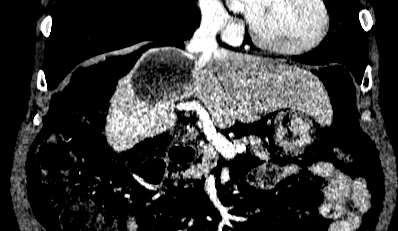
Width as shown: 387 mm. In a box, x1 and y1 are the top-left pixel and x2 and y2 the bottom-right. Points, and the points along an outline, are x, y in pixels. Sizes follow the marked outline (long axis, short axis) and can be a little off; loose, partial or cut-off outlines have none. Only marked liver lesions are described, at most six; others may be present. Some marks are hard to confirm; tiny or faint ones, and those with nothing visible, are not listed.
CT of the liver, portal venous phase, coronal reformat, liver window.
Findings: There is a hypoattenuating lesion in the liver, measuring about 6.5 x 5.2 cm. It measures about 35 HU against about 110 HU in the liver around it. It is partially enhancing, ranging from about 5 to 70 HU. Outline: 157,49 175,49 182,52 185,56 191,59 194,63 194,67 192,71 193,84 188,93 169,100 160,101 151,105 140,99 135,94 132,86 132,74 145,54 149,51.
Conclusion: Hypoattenuating lesion in the liver, up to 6.5 cm here.